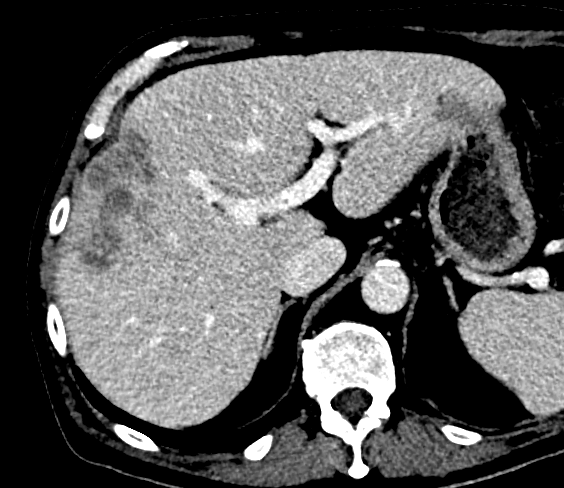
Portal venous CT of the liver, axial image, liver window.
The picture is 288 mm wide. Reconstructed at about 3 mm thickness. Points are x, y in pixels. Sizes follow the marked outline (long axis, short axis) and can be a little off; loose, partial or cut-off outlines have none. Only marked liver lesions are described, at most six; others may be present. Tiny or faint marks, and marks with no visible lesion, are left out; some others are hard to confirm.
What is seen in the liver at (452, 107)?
Hypoattenuating focal lesion in the left liver lobe, about 20 x 16 mm. It is hypoattenuating to the liver parenchyma by about 30 HU (75 versus 105 HU).
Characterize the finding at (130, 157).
Large hypoattenuating mass in the right lobe. It is larger on the slices below. Its attenuation is about 70 HU; the adjacent liver is about 100 HU. It may consist of adjoining lesions.